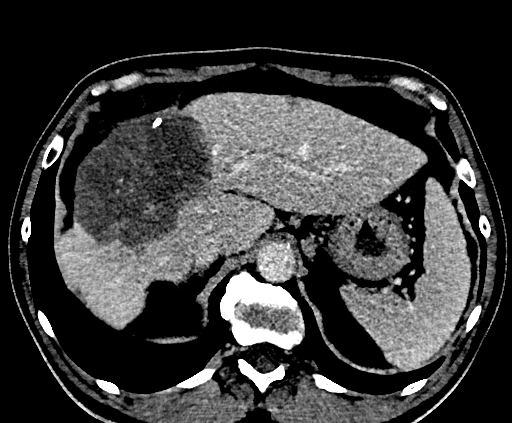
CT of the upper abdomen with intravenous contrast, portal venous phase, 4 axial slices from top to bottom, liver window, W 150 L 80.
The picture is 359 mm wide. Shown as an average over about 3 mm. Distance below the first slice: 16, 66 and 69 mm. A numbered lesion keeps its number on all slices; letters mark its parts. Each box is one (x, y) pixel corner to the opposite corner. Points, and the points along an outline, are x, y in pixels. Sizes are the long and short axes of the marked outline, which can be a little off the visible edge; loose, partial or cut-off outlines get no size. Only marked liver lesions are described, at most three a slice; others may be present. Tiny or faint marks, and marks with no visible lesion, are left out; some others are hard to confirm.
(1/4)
Two focal liver lesions are marked on this slice. (1) Hypoattenuating lesion, 11.0 x 7.8 cm, mostly in the right hepatic lobe, subcapsular, within (76, 114) to (210, 247). (2) 0.7 cm hypoattenuating focal lesion in the left hepatic lobe, within (288, 98) to (297, 107). At this size, lesion 2 is too small to characterize. Lesion 1's attenuation is about 40 HU; the adjacent liver is about 90 HU. It contains markedly hyperattenuating material (over 500 HU) at (154, 124).
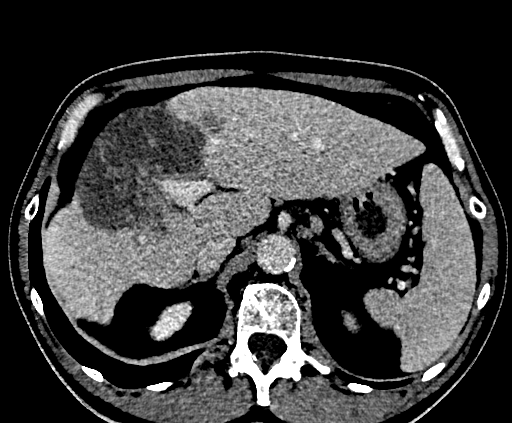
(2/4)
One marked liver lesion appears as two separate parts on this slice. (1a) 10.3 x 7.2 cm poorly enhancing, hypoattenuating part mostly in the right hepatic lobe, abutting the liver capsule, within (78, 109) to (204, 230). (1b) 1.5 x 1.3 cm rounded hypoattenuating part in the left lobe, within (203, 113) to (221, 132). Part 1a is hypoattenuating to the liver parenchyma by about 55 HU (40 versus 95 HU).
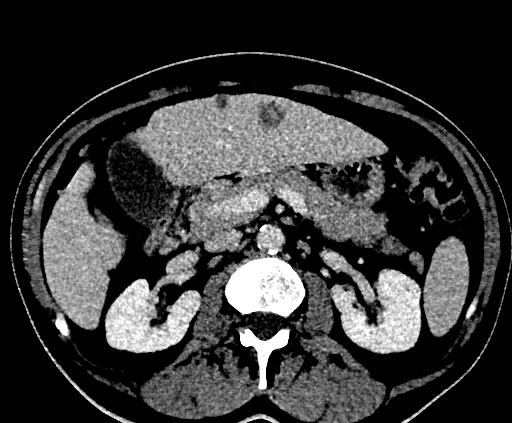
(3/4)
Two focal liver lesions are marked on this slice. (3) Rounded poorly enhancing, hypoattenuating lesion, 2.0 x 1.9 cm, in the left hepatic lobe, within (258, 101) to (284, 128). (4) Hypoattenuating lesion, 0.9 cm, in the left hepatic lobe, within (216, 96) to (227, 108). Lesion 4 is too small to characterize. Lesion 3 measures about 55 HU against about 95 HU in the liver around it.
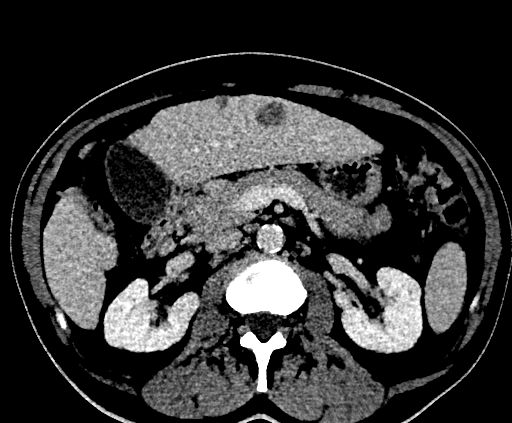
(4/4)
This slice shows two marked liver lesions. (3) Rounded hypoattenuating, poorly enhancing lesion, 2.1 x 1.9 cm, in the left lobe, within (257, 101) to (285, 127). (4) Hypoattenuating lesion, 0.7 cm, in the left liver lobe, within (217, 98) to (226, 106). Lesion 4 is too small to characterize. Lesion 3's attenuation is about 55 HU; the adjacent liver is about 100 HU.
Summary: The scan holds four marked liver lesions in both lobes. The largest is 10.8 x 9.8 x 10.4 cm in extent (transverse x anteroposterior x craniocaudal), about 400 mL.